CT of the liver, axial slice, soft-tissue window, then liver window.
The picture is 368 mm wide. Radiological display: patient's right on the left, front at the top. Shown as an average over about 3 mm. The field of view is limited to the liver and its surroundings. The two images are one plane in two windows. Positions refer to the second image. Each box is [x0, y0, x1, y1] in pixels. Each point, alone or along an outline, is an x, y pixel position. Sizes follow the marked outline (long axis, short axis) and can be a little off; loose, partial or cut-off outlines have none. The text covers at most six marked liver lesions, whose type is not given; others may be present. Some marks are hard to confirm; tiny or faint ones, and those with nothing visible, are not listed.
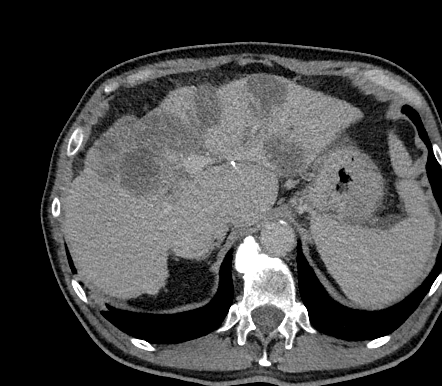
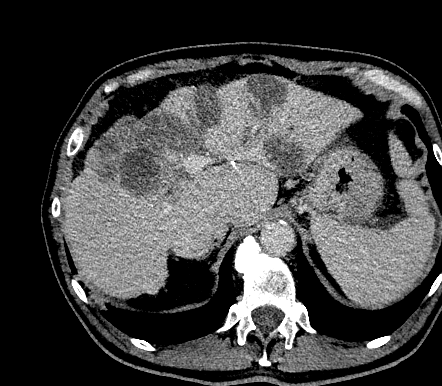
{"findings": "This slice shows three marked areas that join into one lesion outside it. (1a) Lobulated hypoattenuating part mostly in the right hepatic lobe, 122 x 63 mm overall, outline 205,88 215,91 221,119 205,129 207,139 199,153 184,157 171,150 165,154 170,173 155,192 136,195 118,180 99,179 98,146 121,120 139,121 155,112 177,119 185,117 194,94. (1b) 39 x 36 mm rounded hypoattenuating part in the left hepatic lobe, subcapsular, outline 256,74 266,74 273,76 282,80 286,84 287,91 284,102 279,106 275,107 271,111 269,116 263,119 254,117 251,114 248,107 246,82 249,77. (1c) Oval hypoattenuating part, 40 x 29 mm, in the left liver lobe, outline 271,136 280,136 288,141 299,145 305,150 306,160 301,170 294,174 283,175 267,159 263,149 263,143.", "appearance": "Part 1a is hypoattenuating to the liver parenchyma by about 40 HU (40 versus 80 HU). It may consist of adjoining lesions."}